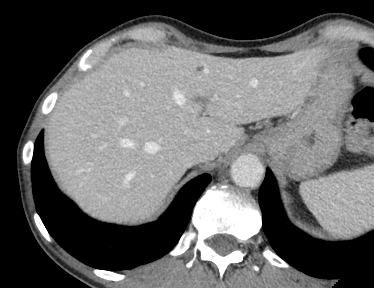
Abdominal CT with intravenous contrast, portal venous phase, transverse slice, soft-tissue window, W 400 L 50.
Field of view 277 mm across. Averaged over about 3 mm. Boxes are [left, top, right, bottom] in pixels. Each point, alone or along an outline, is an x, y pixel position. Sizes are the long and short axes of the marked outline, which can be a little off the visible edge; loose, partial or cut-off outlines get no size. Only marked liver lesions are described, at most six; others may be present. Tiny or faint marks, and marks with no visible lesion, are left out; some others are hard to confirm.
On this image: There is a hypoattenuating lesion in the left hepatic lobe, measuring about 5 mm. It is too small to characterize. Location on the image: [197, 66, 202, 71].
Conclusion: Hypoattenuating lesion in the left hepatic lobe, up to 5 mm here.